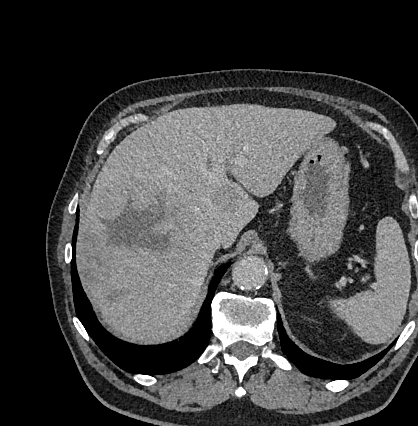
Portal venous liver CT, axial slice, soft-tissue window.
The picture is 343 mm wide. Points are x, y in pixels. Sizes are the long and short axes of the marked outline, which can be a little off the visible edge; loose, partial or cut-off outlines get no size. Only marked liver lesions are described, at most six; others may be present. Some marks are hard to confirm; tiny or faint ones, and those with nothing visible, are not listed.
Description: Two focal liver lesions are marked on this slice. (1) Large mass lesion with heterogeneous enhancement, mainly in the right lobe, at (142, 258). (2) 25 x 23 mm rounded hypoattenuating lesion in the left lobe, at (226, 198).
Conclusion: Multiple liver lesions in both lobes.